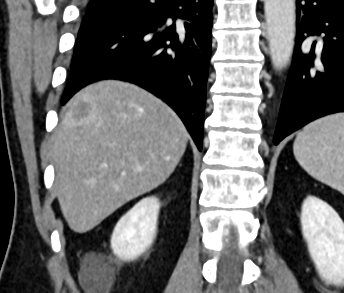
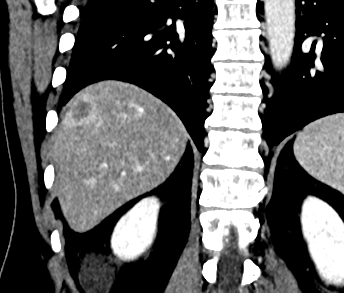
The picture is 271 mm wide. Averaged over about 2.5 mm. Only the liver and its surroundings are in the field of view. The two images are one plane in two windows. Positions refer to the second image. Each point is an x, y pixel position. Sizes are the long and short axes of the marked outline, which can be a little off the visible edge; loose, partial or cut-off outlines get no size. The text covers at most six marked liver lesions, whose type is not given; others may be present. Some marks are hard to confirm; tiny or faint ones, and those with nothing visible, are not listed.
Portal venous abdominal CT, coronal reformat, shown in an abdominal window and a narrow liver window.
There is a round hypoattenuating focal lesion in the right liver lobe, measuring about 17 by 15 mm. It measures about 65 HU against about 95 HU in the liver around it.